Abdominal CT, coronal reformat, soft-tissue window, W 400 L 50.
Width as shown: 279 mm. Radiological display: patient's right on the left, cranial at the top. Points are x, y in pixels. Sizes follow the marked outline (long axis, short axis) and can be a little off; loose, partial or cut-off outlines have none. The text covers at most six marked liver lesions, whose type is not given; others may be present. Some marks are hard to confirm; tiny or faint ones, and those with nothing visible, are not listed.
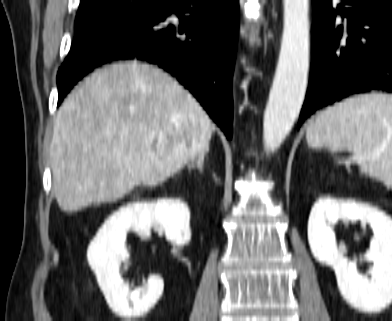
Findings: A lesion is seen mostly in the right hepatic lobe. Its attenuation is heterogeneous, from about 95 to 175 HU. It could be a cluster of lesions or two adjacent lesions that have merged. Location on the image: (179, 137).
IMPRESSION: Lesion mostly in the right hepatic lobe.